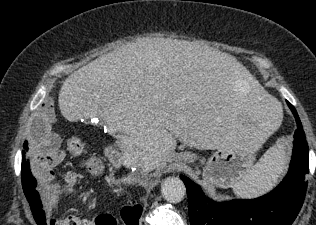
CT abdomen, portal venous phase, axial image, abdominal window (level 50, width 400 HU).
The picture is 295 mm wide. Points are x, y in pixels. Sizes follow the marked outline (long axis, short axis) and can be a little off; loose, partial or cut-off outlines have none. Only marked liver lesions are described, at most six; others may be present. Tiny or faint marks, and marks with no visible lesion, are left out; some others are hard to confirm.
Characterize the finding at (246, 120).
Oval hypoattenuating focal lesion in the liver, about 2.0 x 1.4 cm. It measures about 70 HU against about 95 HU in the liver around it.
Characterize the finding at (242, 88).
Rounded hyperattenuating lesion in the liver, about 1.6 x 1.5 cm. It measures about 135 HU against about 100 HU in the liver around it.